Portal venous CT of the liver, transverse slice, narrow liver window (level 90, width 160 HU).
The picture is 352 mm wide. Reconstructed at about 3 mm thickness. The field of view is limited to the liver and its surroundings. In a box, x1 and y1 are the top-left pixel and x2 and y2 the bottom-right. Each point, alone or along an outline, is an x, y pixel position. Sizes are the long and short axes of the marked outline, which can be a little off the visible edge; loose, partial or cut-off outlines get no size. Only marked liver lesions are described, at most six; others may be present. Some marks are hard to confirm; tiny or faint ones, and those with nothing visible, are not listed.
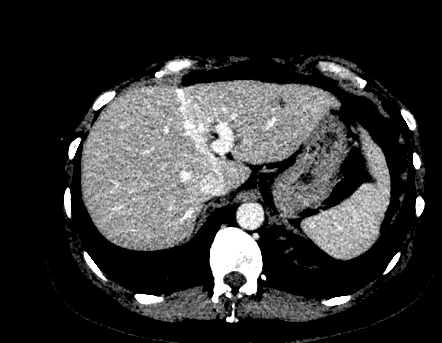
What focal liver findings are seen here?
This slice shows a hypoattenuating focal lesion in the left hepatic lobe.
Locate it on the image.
Location on the image: (280, 102).